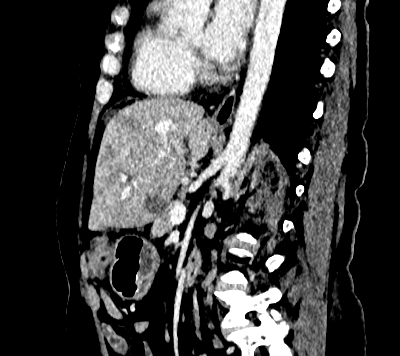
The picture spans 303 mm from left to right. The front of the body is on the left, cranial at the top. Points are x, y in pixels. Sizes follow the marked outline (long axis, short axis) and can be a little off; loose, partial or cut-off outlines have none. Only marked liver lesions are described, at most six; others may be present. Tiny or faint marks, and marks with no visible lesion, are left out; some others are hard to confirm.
CT abdomen with intravenous contrast, portal venous phase, sagittal reconstruction, narrow liver window (level 60, width 150 HU).
A round poorly enhancing, hypoattenuating lesion is seen in the left hepatic lobe; it measures about 18 x 15 mm on this plane. It is hypoattenuating to the liver parenchyma by about 35 HU (45 versus 80 HU).